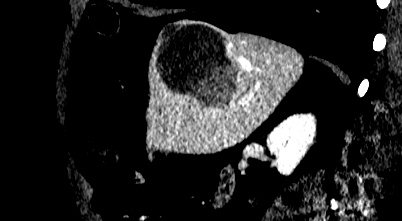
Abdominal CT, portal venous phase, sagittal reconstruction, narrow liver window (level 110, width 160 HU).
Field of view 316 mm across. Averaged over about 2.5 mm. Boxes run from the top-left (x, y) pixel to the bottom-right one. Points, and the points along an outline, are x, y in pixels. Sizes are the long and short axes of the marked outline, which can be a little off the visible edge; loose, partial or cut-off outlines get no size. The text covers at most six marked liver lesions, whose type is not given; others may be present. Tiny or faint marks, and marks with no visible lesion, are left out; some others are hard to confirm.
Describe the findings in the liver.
This plane shows a hypoattenuating mass lesion in the liver, about 7.8 x 5.9 cm.
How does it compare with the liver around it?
It is hypoattenuating to the liver parenchyma by about 95 HU (40 versus 135 HU). It enhances only in part. It is well circumscribed.
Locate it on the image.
Location on the image: (156, 23) to (236, 106).